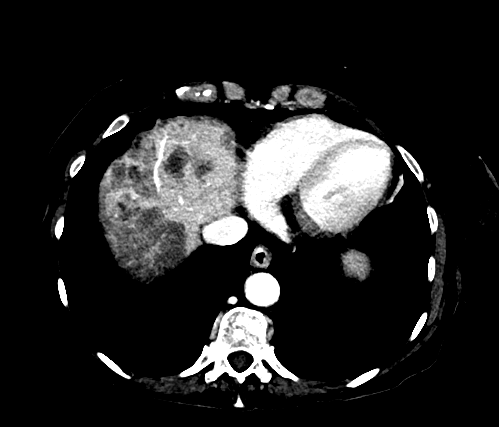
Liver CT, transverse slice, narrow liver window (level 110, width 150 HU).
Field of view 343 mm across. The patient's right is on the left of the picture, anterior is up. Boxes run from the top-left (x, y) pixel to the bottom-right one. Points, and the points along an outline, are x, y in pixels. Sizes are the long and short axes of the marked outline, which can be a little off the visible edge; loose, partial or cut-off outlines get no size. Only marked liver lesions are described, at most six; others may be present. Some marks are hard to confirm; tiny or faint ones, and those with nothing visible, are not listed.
{"findings": "There are at least three marked areas on this slice; they are parts of at least two liver lesions. (1a) Large hypoattenuating part, mostly in the right hepatic lobe, at (162, 244). This slice passes near its upper end. (1b) Lobulated hypoattenuating part in the liver, at (178, 163). It is larger on the slices below. (2) Hypoattenuating focal lesion, in the left hepatic lobe, at (227, 139).", "appearance": "Part 1a's attenuation is about 90 HU; the adjacent liver is about 135 HU. It is heterogeneous, ranging from about 65 to 120 HU. Its outline is notched, as when neighboring lesions touch.", "impression": "Multiple liver lesions in both lobes. All are hypoattenuating to the liver."}